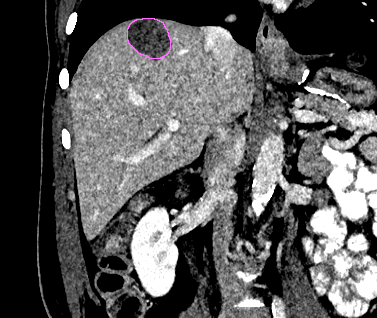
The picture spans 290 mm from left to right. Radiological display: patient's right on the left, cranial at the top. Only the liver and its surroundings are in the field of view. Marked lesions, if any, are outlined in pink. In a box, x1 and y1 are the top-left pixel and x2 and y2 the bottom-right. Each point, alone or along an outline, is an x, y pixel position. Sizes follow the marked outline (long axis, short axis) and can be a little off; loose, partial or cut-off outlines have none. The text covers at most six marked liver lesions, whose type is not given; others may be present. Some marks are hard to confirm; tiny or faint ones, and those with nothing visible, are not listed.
Portal venous liver CT, coronal reconstruction, narrow liver window (level 100, width 200 HU).
Description: This plane shows a poorly enhancing, hypoattenuating mass in the right liver lobe, subcapsular, about 36 by 29 mm. Its attenuation is about 45 HU; the adjacent liver is about 115 HU. It is well circumscribed.
IMPRESSION: Poorly enhancing, hypoattenuating mass, 3.6 cm, in the right liver lobe.